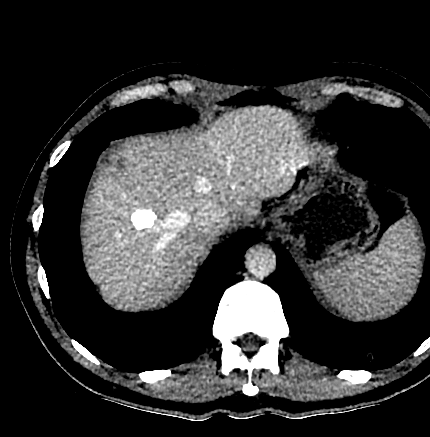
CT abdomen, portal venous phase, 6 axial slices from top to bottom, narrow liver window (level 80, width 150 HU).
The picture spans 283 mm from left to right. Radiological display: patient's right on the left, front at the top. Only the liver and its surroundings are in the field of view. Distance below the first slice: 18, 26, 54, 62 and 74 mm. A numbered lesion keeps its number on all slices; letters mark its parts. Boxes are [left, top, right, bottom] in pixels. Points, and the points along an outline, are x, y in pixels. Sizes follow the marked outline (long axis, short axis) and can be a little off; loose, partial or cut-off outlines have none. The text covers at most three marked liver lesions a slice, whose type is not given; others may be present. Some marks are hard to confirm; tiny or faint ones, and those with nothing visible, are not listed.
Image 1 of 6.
Two focal liver lesions are marked on this slice. (1) Markedly hyperattenuating lesion, 1.5 x 1.3 cm, in the right liver lobe, within [133, 210, 154, 228]. (2) Hypoattenuating lesion in the right lobe, abutting the liver capsule, at (112, 160). It is larger on the slices below. A markedly hyperattenuating focus of over 500 HU lies within lesion 1 at (148, 222).
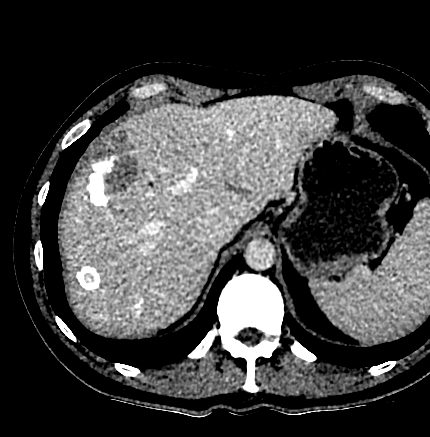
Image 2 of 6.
This slice shows two marked liver lesions. (2) Heterogeneous mass lesion, 5.1 x 3.4 cm, mostly in the right hepatic lobe, within [88, 132, 138, 204]. (3) Rounded hyperattenuating lesion, 1.4 x 1.2 cm, in the right hepatic lobe, within [79, 269, 98, 288]. Lesion 2 contains markedly hyperattenuating material (over 500 HU) at (97, 197).
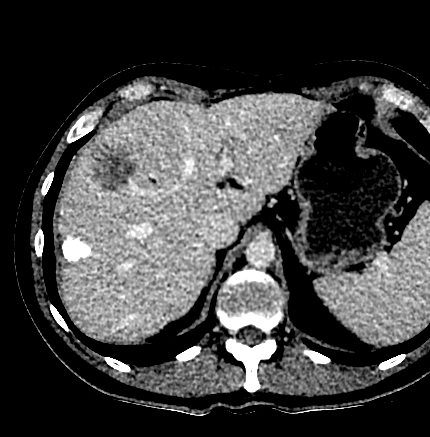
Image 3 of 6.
This slice shows two marked liver lesions. (2) Hypoattenuating lesion, 3.3 x 2.9 cm, in the right liver lobe, within [92, 144, 135, 190]. (4) Markedly hyperattenuating lesion, 1.8 x 1.5 cm, in the right lobe, within [63, 239, 89, 260]. Lesion 2's attenuation is about 65 HU; the adjacent liver is about 100 HU.
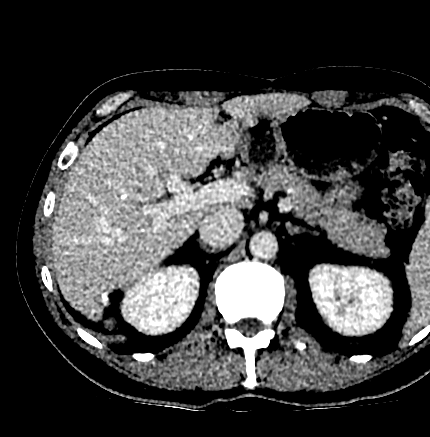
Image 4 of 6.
(5) Hyperattenuating lesion in the right lobe. It is larger on the slices above. Location on the image: (105, 301).
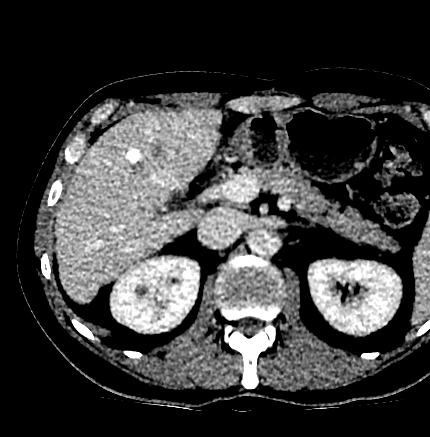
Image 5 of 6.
One marked liver lesion appears as two separate parts on this slice. (6a) Hypoattenuating part in the liver, at (157, 149). This slice passes near its upper end. (6b) Markedly hyperattenuating part in the right lobe, at (133, 155). It is larger on the slices below.
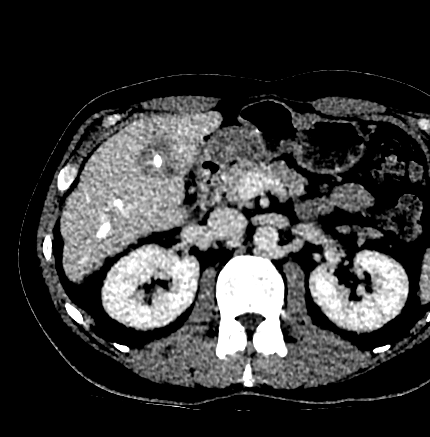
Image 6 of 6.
(6) There is a round heterogeneous mass in the liver, measuring about 3.0 x 2.8 cm. It lies within [137, 136, 179, 178].
IMPRESSION: Six marked liver lesions are seen on these slices.